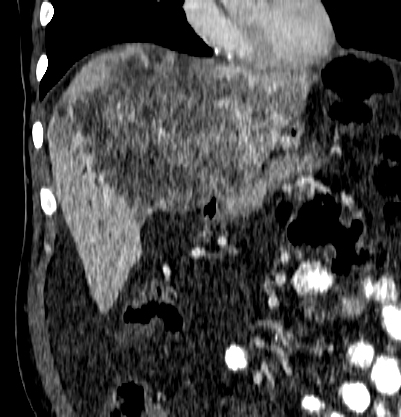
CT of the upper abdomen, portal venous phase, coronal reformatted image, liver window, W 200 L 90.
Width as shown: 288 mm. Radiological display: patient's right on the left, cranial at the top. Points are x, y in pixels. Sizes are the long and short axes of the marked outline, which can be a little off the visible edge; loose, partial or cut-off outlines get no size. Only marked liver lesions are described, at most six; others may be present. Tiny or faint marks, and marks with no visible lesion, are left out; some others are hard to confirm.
{"findings": "This plane shows a large lobulated hypoattenuating mass lesion in the liver.", "appearance": "It measures about 65 HU against about 100 HU in the liver around it. It enhances only in part, measuring from about 30 to 95 HU. Its outline is notched, as when neighboring lesions touch.", "position": "(159, 134).", "impression": "Large lobulated hypoattenuating mass lesion in the liver."}